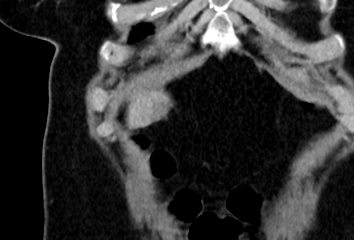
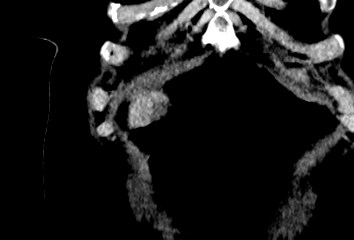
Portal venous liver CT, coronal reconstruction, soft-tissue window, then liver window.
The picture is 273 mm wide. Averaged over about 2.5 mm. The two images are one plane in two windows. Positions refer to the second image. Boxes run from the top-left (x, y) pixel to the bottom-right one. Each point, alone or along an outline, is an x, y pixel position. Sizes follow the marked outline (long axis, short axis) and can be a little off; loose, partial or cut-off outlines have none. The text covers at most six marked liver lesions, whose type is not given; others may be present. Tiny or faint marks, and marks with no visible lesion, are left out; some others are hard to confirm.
This plane shows a hypoattenuating lesion in the left liver lobe, subcapsular, about 13 by 11 mm. It is hypoattenuating to the liver parenchyma by about 35 HU (65 versus 100 HU). Its edge follows 157,101 165,101 169,104 169,108 165,111 164,114 155,113 153,104 155,104.